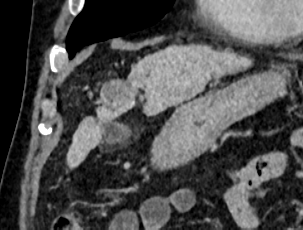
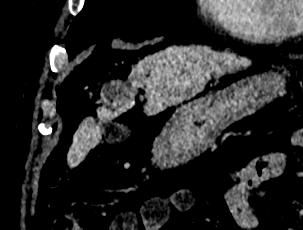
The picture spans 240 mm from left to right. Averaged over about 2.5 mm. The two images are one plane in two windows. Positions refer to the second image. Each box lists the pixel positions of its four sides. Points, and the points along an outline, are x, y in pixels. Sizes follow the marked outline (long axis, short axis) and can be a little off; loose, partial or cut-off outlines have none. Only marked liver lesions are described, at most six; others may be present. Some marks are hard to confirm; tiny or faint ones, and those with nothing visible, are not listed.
Abdominal CT, coronal reconstruction, shown in an abdominal window and a narrow liver window.
Hypoattenuating mass in the liver, subcapsular. It is hypoattenuating to the liver parenchyma by about 35 HU (65 versus 100 HU). It is heterogeneous, ranging from about 40 to 110 HU. Position: (116, 97).